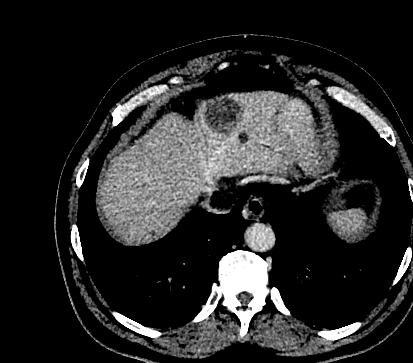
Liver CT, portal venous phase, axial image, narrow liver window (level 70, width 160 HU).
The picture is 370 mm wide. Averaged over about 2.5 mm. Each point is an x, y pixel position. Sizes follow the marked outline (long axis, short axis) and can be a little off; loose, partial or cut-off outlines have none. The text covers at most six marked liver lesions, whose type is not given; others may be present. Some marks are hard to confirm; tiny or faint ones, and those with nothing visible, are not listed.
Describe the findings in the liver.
At least two marked liver lesions are seen on this slice. (1) 35 by 33 mm rounded hypoattenuating, poorly enhancing lesion in the liver, at (222, 115). (2) 10 by 9 mm rounded hypoattenuating lesion in the liver, at (243, 137).
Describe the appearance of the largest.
Lesion 1's attenuation is about 35 HU; the adjacent liver is about 85 HU.